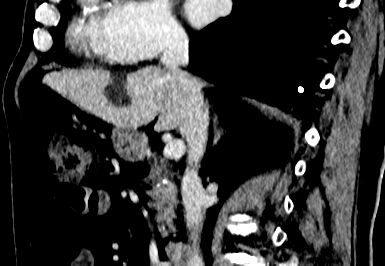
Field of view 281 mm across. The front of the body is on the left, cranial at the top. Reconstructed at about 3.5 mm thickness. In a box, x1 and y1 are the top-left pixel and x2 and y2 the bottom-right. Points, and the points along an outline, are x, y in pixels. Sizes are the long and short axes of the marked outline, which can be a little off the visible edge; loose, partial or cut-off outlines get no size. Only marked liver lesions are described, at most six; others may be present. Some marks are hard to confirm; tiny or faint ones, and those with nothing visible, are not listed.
CT abdomen, sagittal reformatted image, liver window, W 150 L 60.
Findings: An oval hypoattenuating lesion is seen mostly in the left hepatic lobe; it measures about 2.8 x 1.8 cm on this plane. Its attenuation is about 15 HU; the adjacent liver is about 85 HU. It is well defined. Outline: 114,70 121,70 126,74 126,88 130,96 130,103 127,106 113,106 108,102 105,96 104,88 111,80 111,73.
Impression: Oval hypoattenuating lesion mostly in the left hepatic lobe, up to 2.8 cm here.